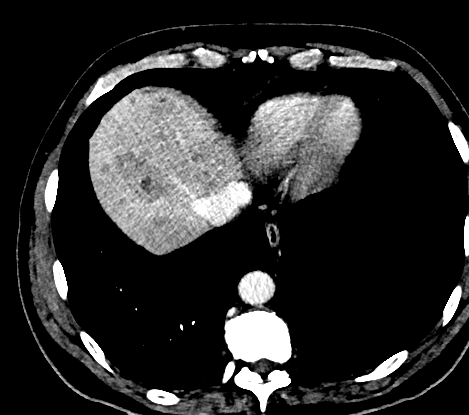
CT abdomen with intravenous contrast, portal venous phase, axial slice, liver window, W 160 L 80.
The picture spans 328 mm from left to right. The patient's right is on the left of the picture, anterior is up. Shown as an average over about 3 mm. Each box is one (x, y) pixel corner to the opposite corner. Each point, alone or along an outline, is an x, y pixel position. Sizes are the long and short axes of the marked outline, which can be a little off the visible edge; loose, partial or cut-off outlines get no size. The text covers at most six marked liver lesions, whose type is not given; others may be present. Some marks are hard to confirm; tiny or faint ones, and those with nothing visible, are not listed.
One marked liver lesion appears as at least two separate parts on this slice. (1a) 44 by 20 mm hypoattenuating part mainly in the right lobe, outline 125,151 131,151 144,158 150,165 161,173 168,184 167,191 164,194 155,199 151,199 137,183 125,179 117,171 114,166 115,158 117,155. (1b) 5 mm hypoattenuating part in the right liver lobe, within (102, 166) to (108, 171). Part 1a's attenuation is about 90 HU; the adjacent liver is about 110 HU.